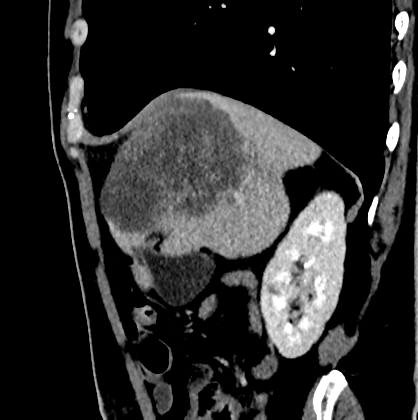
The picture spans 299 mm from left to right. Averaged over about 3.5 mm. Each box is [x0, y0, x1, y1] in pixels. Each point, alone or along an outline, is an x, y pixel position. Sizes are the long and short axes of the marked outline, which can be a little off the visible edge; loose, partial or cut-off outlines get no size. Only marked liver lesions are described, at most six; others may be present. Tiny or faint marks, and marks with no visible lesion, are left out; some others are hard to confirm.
CT of the upper abdomen, portal venous phase, sagittal reformatted image, liver window.
Description: There is a large poorly enhancing, hypoattenuating lesion mostly in the right hepatic lobe, abutting the liver capsule. It is hypoattenuating to the liver parenchyma by about 45 HU (45 versus 90 HU). Position: (188, 154).
Impression: Large poorly enhancing, hypoattenuating lesion mostly in the right hepatic lobe on this plane.